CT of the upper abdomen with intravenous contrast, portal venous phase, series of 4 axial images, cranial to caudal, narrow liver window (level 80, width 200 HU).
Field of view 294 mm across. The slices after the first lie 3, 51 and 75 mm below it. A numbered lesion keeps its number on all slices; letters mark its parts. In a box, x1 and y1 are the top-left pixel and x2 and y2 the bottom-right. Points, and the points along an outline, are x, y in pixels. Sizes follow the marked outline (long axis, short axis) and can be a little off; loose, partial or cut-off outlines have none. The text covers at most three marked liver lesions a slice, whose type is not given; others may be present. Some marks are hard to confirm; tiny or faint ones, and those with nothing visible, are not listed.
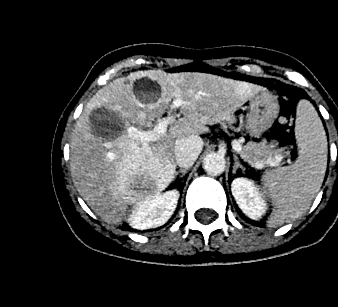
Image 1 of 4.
Three marked liver lesions are seen on this slice. (1) Mass with heterogeneous enhancement, mostly in the right hepatic lobe, at (146, 175). (2) Hypoattenuating, poorly enhancing lesion, 34 by 27 mm, in the right hepatic lobe, within x1=89 y1=107 x2=125 y2=140. (3) Rounded hypoattenuating focal lesion, 26 by 22 mm, in the liver, within x1=133 y1=77 x2=160 y2=103. Lesion 1 ranges from about 80 to 145 HU.
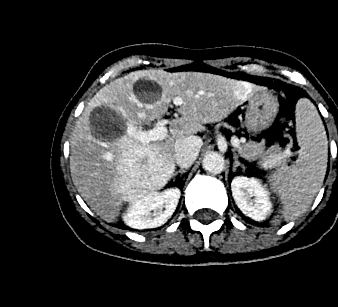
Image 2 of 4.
Four marked liver lesions are seen on this slice. (1) Slightly hyperattenuating lesion, mostly in the right hepatic lobe, at (146, 168). (2) 35 by 30 mm round poorly enhancing, hypoattenuating lesion in the right hepatic lobe, within x1=89 y1=106 x2=126 y2=141. (3) 26 by 21 mm hypoattenuating lesion in the liver, within x1=133 y1=78 x2=161 y2=103. Lesion 1's attenuation is about 130 HU; the adjacent liver is about 115 HU.
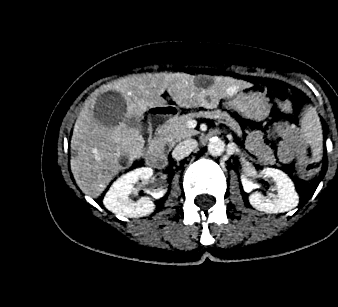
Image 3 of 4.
Five focal liver lesions are marked on this slice. (4) 44 by 33 mm hypoattenuating, poorly enhancing lesion in the right liver lobe, anteriorly, within x1=91 y1=90 x2=138 y2=127. (5) Ovoid poorly enhancing, hypoattenuating lesion, 17 by 13 mm, in the left liver lobe, abutting the liver capsule, within x1=194 y1=74 x2=213 y2=88. (6) Hypoattenuating lesion, 11 by 10 mm, in the right liver lobe, subcapsular, within x1=119 y1=155 x2=129 y2=167. Lesion 4's attenuation is about 50 HU; the adjacent liver is about 100 HU.
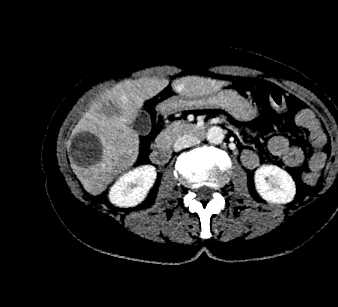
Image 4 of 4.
Two marked liver lesions are seen on this slice. (7) 32 by 30 mm hypoattenuating mass lesion in the right lobe, within x1=70 y1=131 x2=102 y2=167. (4) Hypoattenuating focal lesion, in the right liver lobe, toward the front, at (110, 109). It is larger on the slices above. Lesion 7 is hypoattenuating to the liver parenchyma by about 65 HU (35 versus 100 HU). It is well circumscribed.
IMPRESSION: The scan holds more than 15 marked liver lesions in both lobes.